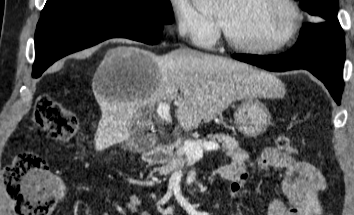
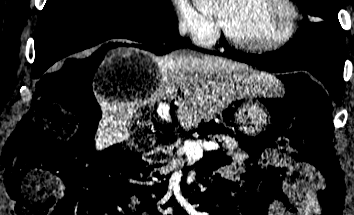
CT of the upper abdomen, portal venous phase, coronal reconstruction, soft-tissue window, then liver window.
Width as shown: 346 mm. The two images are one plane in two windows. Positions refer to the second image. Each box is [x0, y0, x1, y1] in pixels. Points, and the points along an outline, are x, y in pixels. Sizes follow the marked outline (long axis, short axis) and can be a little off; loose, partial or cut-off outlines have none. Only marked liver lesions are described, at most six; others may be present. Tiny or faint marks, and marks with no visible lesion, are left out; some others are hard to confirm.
FINDINGS: A hypoattenuating lesion is seen in the liver, subcapsular; it measures about 66 x 54 mm on this plane. Its attenuation is about 30 HU; the adjacent liver is about 100 HU. Location on the image: [93, 49, 159, 101].
IMPRESSION: Hypoattenuating lesion, 6.6 cm, in the liver.